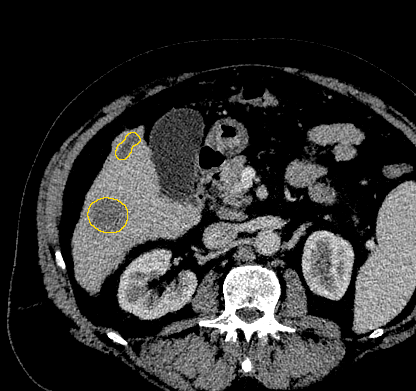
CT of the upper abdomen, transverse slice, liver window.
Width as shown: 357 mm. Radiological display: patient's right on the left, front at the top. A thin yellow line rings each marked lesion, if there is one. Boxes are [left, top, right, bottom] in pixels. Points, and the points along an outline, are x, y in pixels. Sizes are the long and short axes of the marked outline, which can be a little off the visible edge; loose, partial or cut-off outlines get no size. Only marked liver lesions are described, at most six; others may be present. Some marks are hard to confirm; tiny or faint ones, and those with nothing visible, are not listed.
This slice shows two marked liver lesions. (1) 3.4 x 2.9 cm rounded hypoattenuating lesion in the right lobe, at (108, 215). (2) Hypoattenuating lesion, 2.5 x 1.1 cm, mostly in the right hepatic lobe, at (123, 150). Lesion 1's attenuation is about 45 HU; the adjacent liver is about 75 HU.